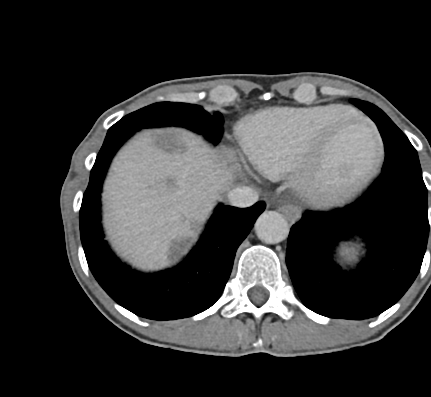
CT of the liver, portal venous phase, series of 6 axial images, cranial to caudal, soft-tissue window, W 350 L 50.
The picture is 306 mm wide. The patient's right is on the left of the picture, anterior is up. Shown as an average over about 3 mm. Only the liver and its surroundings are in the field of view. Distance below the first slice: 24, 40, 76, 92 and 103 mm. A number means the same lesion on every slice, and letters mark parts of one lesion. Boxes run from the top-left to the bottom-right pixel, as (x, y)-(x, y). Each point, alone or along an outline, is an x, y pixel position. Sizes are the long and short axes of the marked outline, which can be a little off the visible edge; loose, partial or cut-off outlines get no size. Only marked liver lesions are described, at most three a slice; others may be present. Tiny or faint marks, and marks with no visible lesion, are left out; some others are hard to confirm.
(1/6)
This slice shows four marked areas, which belong to two liver lesions. (1a) Oval poorly enhancing, hypoattenuating part, in the liver, abutting the liver capsule, at (171, 142). It is larger on the slices below. (2a) Poorly enhancing, hypoattenuating part in the right lobe, toward the back, at (179, 248). It is larger on the slices below. (1b) Hypoattenuating part in the right liver lobe, at (169, 183). This slice passes near its upper end. Part 1a's attenuation is about 50 HU; the adjacent liver is about 95 HU.
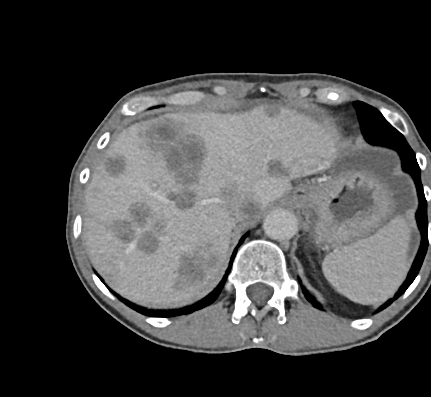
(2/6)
This slice shows seven marked liver lesions. (1) Lobulated poorly enhancing, hypoattenuating lesion, 67 x 38 mm overall, in the liver, within (141, 117)-(205, 209). (3) Hypoattenuating, poorly enhancing mass lesion in the right hepatic lobe, at (141, 217). It is larger on the slices below. (2) 40 x 25 mm oval hypoattenuating, poorly enhancing lesion mostly in the right hepatic lobe, within (175, 242)-(220, 289). Lesion 1 measures about 50 HU against about 95 HU in the liver around it. It could be a cluster of lesions or two adjacent lesions that have merged.
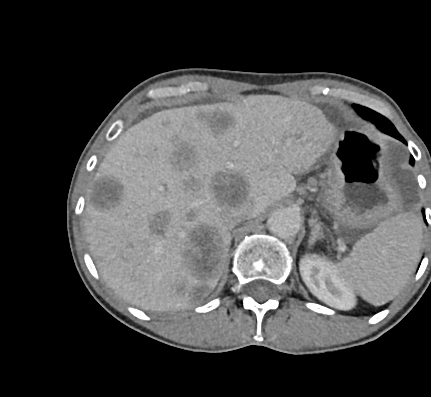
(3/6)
There are seven marked areas on this slice; they are parts of six liver lesions. (2) Hypoattenuating lesion, 55 x 32 mm overall, in the liver, within (174, 224)-(225, 299). (4) Poorly enhancing, hypoattenuating mass lesion, 31 x 26 mm, in the liver, within (209, 171)-(249, 208). (1) Lobulated hypoattenuating mass lesion in the liver, at (183, 158). It is larger on the slices above. Lesion 2's attenuation is about 50 HU; the adjacent liver is about 90 HU. It enhances only in part, measuring from about 20 to 75 HU.
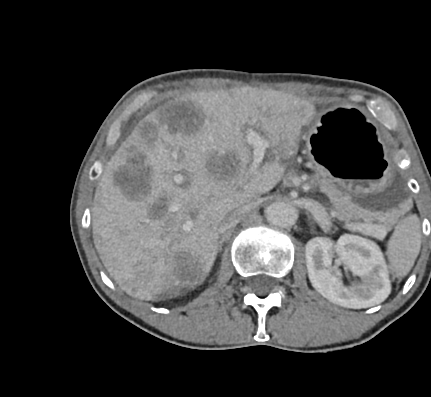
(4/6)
This slice shows three marked areas, which belong to two liver lesions. (3a) Hypoattenuating, poorly enhancing part mostly in the right hepatic lobe, 89 x 44 mm overall, outline (187, 99) (204, 113) (199, 131) (182, 135) (161, 129) (154, 145) (145, 150) (152, 169) (152, 193) (167, 192) (171, 197) (168, 216) (152, 219) (149, 200) (125, 196) (114, 184) (113, 172) (124, 162) (126, 148) (140, 143) (138, 128) (142, 122) (153, 120) (168, 102). (2) Hypoattenuating, poorly enhancing lesion in the right lobe, toward the back, at (184, 269). (3b) Rounded hypoattenuating, poorly enhancing part, 25 x 22 mm, in the liver, within (206, 151)-(240, 180). Part 3a measures about 45 HU against about 90 HU in the liver around it. It may consist of adjoining lesions.
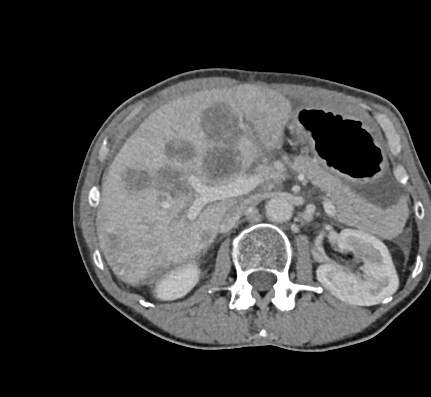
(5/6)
At least three marked liver lesions are seen on this slice. (3) Poorly enhancing, hypoattenuating mass in the liver, 95 x 51 mm overall, within (122, 102)-(244, 197). (5) 11 x 10 mm hypoattenuating lesion in the right hepatic lobe, within (105, 234)-(118, 248). (6) Hypoattenuating lesion, 8 mm, in the liver, within (202, 232)-(211, 241). Lesion 3 measures about 45 HU against about 95 HU in the liver around it. It could be a cluster of lesions or two adjacent lesions that have merged.
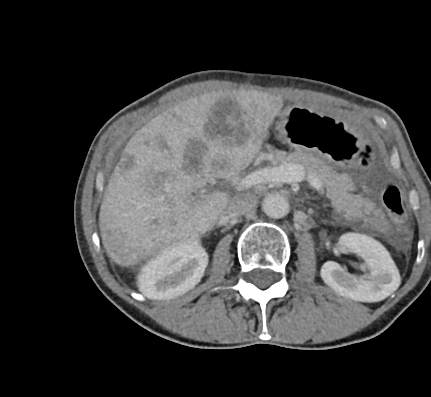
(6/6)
This slice shows four marked areas, which belong to two liver lesions. (3a) Hypoattenuating, poorly enhancing part, 63 x 36 mm overall, in the liver, outline (221, 97) (230, 97) (238, 103) (251, 122) (251, 135) (245, 143) (233, 148) (224, 148) (215, 143) (209, 145) (208, 156) (211, 159) (226, 160) (227, 167) (224, 170) (215, 171) (207, 166) (200, 174) (187, 174) (179, 167) (181, 150) (188, 139) (203, 136) (207, 111). (3b) Hypoattenuating part in the right liver lobe, at (160, 178). (7) 11 x 11 mm poorly enhancing, hypoattenuating lesion in the right hepatic lobe, within (120, 154)-(134, 169). Part 3a's attenuation is about 50 HU; the adjacent liver is about 90 HU. It could be a cluster of lesions or two adjacent lesions that have merged.
Conclusion: These slices show 12 marked liver lesions in both lobes.